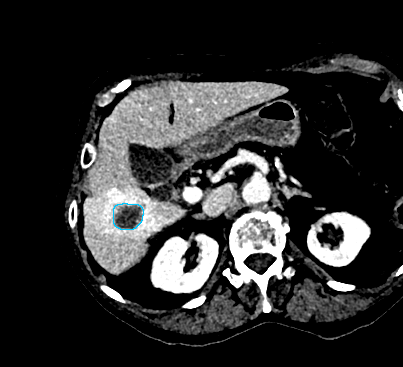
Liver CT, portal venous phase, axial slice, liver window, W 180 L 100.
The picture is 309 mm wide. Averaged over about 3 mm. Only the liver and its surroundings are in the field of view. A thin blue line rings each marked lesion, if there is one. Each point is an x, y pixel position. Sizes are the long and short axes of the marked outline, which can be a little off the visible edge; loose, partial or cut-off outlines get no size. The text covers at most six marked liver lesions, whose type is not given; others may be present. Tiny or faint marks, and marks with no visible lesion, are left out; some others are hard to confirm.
On this image: A hypoattenuating lesion is seen in the right liver lobe; it measures about 24 by 21 mm on this slice. It enhances only in part, measuring from about 30 to 100 HU.
Impression: Hypoattenuating lesion in the right liver lobe, up to 2.4 cm here.